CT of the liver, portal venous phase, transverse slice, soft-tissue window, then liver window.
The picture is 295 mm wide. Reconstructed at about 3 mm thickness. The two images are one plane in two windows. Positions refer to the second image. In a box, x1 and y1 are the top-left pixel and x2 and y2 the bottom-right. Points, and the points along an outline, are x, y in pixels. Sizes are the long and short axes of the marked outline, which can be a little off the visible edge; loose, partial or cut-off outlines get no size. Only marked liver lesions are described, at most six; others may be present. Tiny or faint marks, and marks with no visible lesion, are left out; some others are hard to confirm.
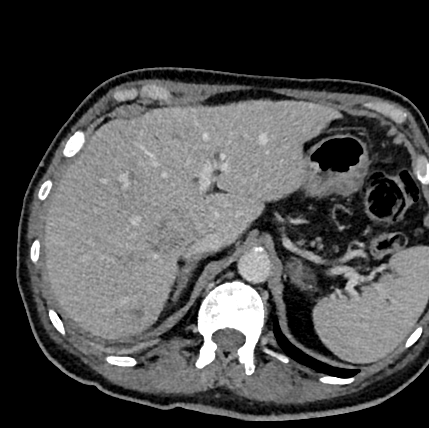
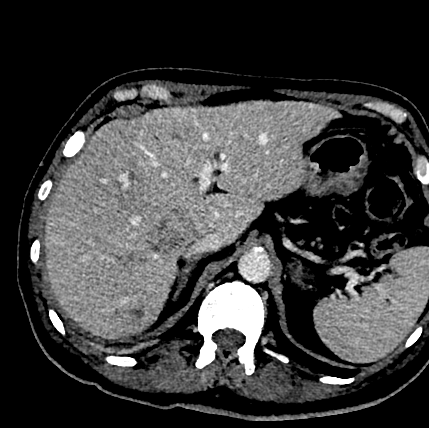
FINDINGS: This slice shows three marked liver lesions. (1) Ovoid hypoattenuating mass lesion, 35 by 27 mm, in the liver, outline 176,213 182,215 187,220 192,222 196,231 195,237 190,244 180,252 163,254 154,251 147,241 147,232 163,219 172,217. (2) Faintly hypoattenuating focal lesion in the liver, at (182, 130). This slice passes near its upper end. (3) 7 mm hypoattenuating lesion in the right liver lobe, toward the back, outline 135,309 141,310 142,314 140,316 136,316 133,313. At this size, lesion 3 is too small to characterize. Lesion 1 is hypoattenuating to the liver parenchyma by about 20 HU (75 versus 95 HU).
Impression: Three liver lesions, the largest 3.5 cm on this slice. All are hypoattenuating to the liver.